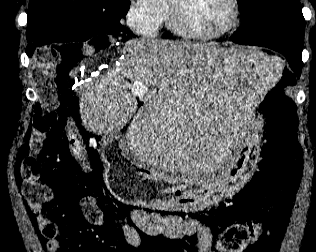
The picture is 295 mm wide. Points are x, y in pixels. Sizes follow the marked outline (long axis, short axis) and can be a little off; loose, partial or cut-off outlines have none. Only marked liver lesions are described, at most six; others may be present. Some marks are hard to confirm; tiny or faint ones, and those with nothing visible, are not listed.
CT of the liver, portal venous phase, coronal reconstruction, narrow liver window (level 80, width 180 HU).
{"findings": "This plane shows a mildly hypoattenuating lesion in the liver.", "appearance": "It measures about 80 HU against about 95 HU in the liver around it.", "position": "(245, 81).", "impression": "Mildly hypoattenuating lesion in the liver."}